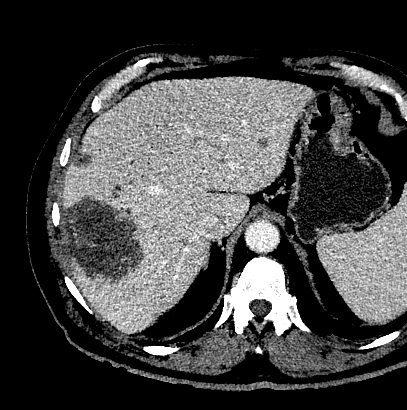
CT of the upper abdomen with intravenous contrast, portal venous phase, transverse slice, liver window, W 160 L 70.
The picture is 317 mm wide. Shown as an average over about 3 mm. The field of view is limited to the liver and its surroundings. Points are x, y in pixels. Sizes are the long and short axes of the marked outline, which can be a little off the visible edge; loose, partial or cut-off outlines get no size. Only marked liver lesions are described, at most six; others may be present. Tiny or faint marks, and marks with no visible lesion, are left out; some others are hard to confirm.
This slice shows three marked liver lesions. (1) Hypoattenuating lesion, 71 by 57 mm, in the right liver lobe, at (101, 241). (2) Poorly enhancing, hypoattenuating lesion, in the right hepatic lobe, at (80, 159). (3) Hypoattenuating lesion, 8 mm, in the left lobe, at (262, 142). Lesion 1 is hypoattenuating to the liver parenchyma by about 65 HU (30 versus 95 HU).